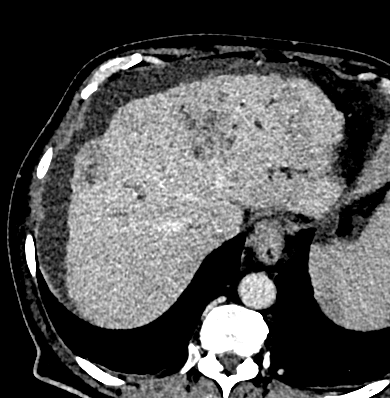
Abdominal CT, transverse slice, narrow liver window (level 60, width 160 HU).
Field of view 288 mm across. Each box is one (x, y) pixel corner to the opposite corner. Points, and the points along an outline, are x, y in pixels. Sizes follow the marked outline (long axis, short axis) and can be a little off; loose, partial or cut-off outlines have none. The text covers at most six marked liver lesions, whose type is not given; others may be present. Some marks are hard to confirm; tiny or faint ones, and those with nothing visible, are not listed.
FINDINGS: Two focal liver lesions are marked on this slice. (1) Hypoattenuating lesion, in the left liver lobe, at (208, 135). (2) Hypoattenuating lesion, 32 x 18 mm, in the right hepatic lobe, outline 90,143 99,144 103,149 106,157 104,175 93,184 80,182 77,179 79,169 85,161 85,148. Lesion 1's attenuation is about 70 HU; the adjacent liver is about 90 HU.
Summary: Two liver lesions in both lobes on this slice.